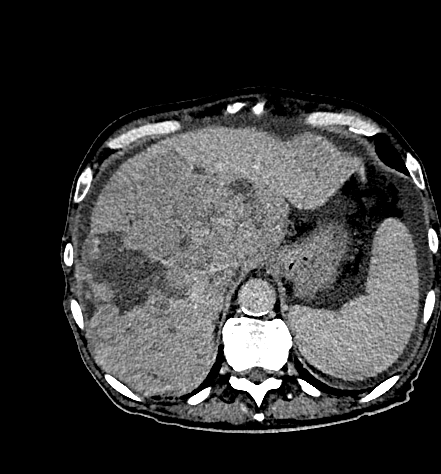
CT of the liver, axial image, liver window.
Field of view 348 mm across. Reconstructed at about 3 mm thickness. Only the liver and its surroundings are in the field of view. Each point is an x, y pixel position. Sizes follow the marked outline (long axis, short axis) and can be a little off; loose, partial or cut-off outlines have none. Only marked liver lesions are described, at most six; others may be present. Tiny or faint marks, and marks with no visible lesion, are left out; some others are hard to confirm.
This slice shows two marked liver lesions. (1) Large heterogeneous lesion, mainly in the right lobe, at (140, 324). (2) Large heterogeneous mass, in the liver, at (196, 202). Lesion 1 is heterogeneous, ranging from about 20 to 75 HU.